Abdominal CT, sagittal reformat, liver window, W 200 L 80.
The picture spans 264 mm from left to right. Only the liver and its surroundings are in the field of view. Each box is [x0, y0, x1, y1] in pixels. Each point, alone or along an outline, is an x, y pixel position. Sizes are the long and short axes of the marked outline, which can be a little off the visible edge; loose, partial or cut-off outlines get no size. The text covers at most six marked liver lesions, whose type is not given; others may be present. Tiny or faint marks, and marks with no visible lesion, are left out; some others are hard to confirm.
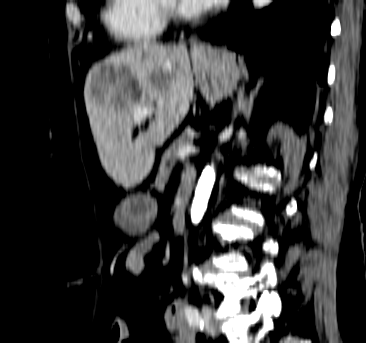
On this image: One marked liver lesion appears as at least two separate parts on this plane. (1a) Hypoattenuating part, 41 x 36 mm, in the left hepatic lobe, within [88, 62, 140, 110]. (1b) Hypoattenuating part, 20 x 16 mm, in the left lobe, within [150, 66, 171, 93]. Part 1a measures about 70 HU against about 105 HU in the liver around it.